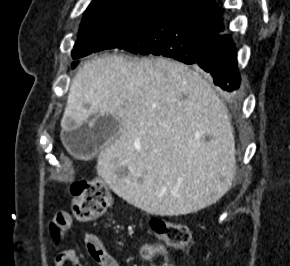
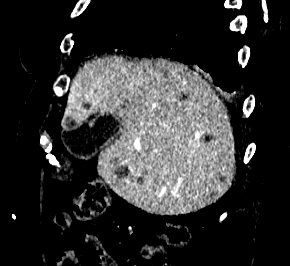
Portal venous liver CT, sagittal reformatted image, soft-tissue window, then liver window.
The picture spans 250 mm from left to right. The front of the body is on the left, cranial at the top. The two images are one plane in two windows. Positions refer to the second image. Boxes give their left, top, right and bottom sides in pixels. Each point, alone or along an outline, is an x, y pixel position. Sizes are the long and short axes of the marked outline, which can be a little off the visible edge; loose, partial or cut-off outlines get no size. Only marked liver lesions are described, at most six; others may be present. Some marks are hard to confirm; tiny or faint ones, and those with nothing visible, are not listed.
On this image: Eight marked liver lesions are seen on this plane. (1) Poorly enhancing, hypoattenuating lesion, 12 by 11 mm, in the right liver lobe, outline (118, 166) (127, 167) (128, 170) (125, 176) (118, 177) (115, 174) (115, 170). (2) 10 by 10 mm round poorly enhancing, hypoattenuating lesion in the right hepatic lobe, anteriorly, outline (69, 117) (75, 120) (75, 124) (71, 128) (68, 128) (65, 124) (66, 119). (3) 8 mm hypoattenuating lesion in the right lobe, anteriorly, within left=82, top=102, right=90, bottom=108. (4) 8 mm hypoattenuating lesion in the right liver lobe, within left=179, top=93, right=186, bottom=100. (5) Hypoattenuating lesion, in the right hepatic lobe, posteriorly, at (212, 194). This plane passes near its edge. (6) 7 mm hypoattenuating lesion in the right liver lobe, posteriorly, outline (206, 134) (209, 134) (211, 137) (208, 141) (204, 139). At this size, lesions 4 and 6 are too small to characterize. Lesion 1 is hypoattenuating to the liver parenchyma by about 60 HU (50 versus 110 HU). Its margin is well defined.
Conclusion: Multiple liver lesions in the right lobe, up to 1.2 cm here. All are hypoattenuating to the liver.